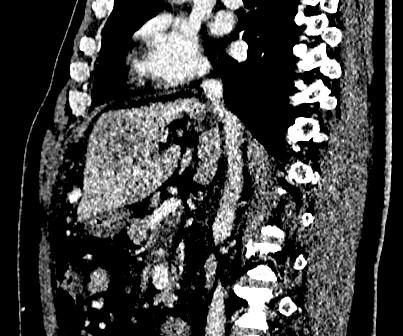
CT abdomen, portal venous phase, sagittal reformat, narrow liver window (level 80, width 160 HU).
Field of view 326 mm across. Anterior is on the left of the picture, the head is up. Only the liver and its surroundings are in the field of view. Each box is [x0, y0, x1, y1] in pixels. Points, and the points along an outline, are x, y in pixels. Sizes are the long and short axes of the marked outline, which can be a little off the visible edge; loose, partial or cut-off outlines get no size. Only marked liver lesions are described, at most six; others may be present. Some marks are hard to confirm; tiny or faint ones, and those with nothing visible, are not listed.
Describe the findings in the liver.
This plane shows a rounded hypoattenuating mass lesion in the left lobe, about 49 by 45 mm.
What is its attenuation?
It is hypoattenuating to the liver parenchyma by about 20 HU (80 versus 100 HU). It enhances unevenly, from about 45 to 110 HU.
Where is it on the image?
Its bounding box is [90, 113, 145, 171].